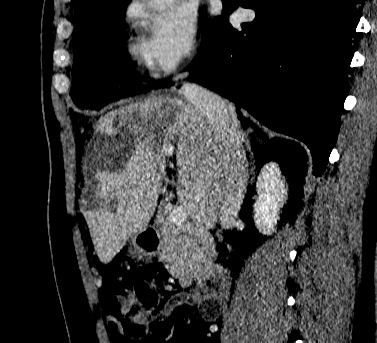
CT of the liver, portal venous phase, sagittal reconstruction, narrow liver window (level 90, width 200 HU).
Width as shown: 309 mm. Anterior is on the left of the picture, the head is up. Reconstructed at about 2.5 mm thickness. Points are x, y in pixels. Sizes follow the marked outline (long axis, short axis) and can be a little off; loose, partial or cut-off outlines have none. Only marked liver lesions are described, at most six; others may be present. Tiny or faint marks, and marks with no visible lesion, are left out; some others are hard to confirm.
Findings: This plane shows at least two marked areas that join into one lesion outside it. (1a) Poorly enhancing, hypoattenuating part in the liver, 95 x 35 mm overall, at (113, 151). (1b) Hypoattenuating part, in the liver, at (170, 110). Part 1a is hypoattenuating to the liver parenchyma by about 50 HU (50 versus 100 HU). Its outline is notched, as when neighboring lesions touch.